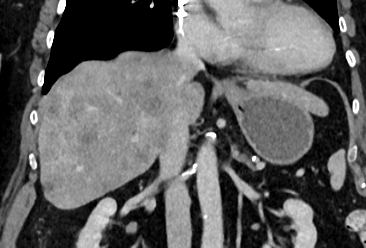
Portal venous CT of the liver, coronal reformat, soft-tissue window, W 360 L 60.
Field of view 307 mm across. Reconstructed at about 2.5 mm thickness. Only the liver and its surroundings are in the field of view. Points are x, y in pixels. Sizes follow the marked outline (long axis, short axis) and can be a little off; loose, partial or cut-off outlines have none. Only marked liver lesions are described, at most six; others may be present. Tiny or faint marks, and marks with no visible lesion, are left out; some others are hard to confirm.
On this image: This plane shows at least seven marked liver lesions. (1) Large hypoattenuating mass lesion, in the liver, at (147, 95). (2) Rounded hypoattenuating, poorly enhancing lesion, 1.7 x 1.5 cm, in the right hepatic lobe, at (87, 138). (3) Hypoattenuating lesion, in the right liver lobe, at (52, 109). (4) Hypoattenuating, poorly enhancing lesion in the right liver lobe, abutting the liver capsule, at (49, 185). (5) Hypoattenuating focal lesion, in the right lobe, at (77, 107). (6) 0.7 cm hypoattenuating lesion in the liver, at (136, 59). Lesion 6 is too small to characterize. Lesion 1 is hypoattenuating to the liver parenchyma by about 20 HU (70 versus 90 HU). It may consist of adjoining lesions.
Conclusion: Multiple liver lesions. All are hypoattenuating to the liver.